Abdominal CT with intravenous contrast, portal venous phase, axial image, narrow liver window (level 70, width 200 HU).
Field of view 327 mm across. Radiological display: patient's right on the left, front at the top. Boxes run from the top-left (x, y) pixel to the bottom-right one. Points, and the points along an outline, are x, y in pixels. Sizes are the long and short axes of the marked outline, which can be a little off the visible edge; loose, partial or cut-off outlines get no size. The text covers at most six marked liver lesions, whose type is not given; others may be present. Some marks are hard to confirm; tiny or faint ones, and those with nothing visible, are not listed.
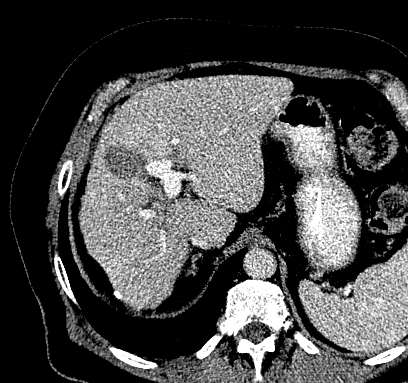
This slice shows an ovoid poorly enhancing, hypoattenuating mass mostly in the right hepatic lobe, about 37 by 27 mm. It is hypoattenuating to the liver parenchyma by about 40 HU (55 versus 95 HU). Position: (103, 146) to (145, 177).